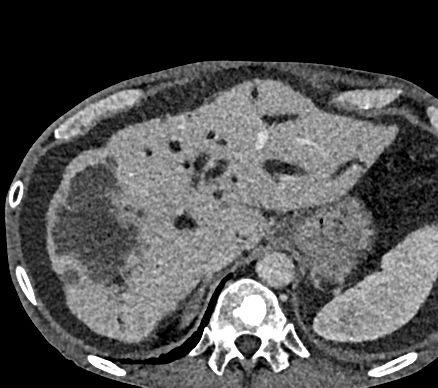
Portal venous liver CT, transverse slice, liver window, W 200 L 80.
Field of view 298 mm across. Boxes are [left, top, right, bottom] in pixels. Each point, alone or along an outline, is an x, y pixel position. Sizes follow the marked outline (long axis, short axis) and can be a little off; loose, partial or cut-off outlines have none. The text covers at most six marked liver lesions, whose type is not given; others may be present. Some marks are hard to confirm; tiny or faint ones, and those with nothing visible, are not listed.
- Findings: One marked liver lesion appears as two separate parts on this slice. (1a) Lobulated hypoattenuating, poorly enhancing part in the right hepatic lobe, 8.7 x 6.3 cm overall, within [50, 157, 143, 284]. (1b) Round hypoattenuating, poorly enhancing part, 1.3 x 1.1 cm, in the right lobe, toward the back, within [62, 269, 81, 284].
- Appearance: Part 1a is hypoattenuating to the liver parenchyma by about 55 HU (40 versus 95 HU). It could be a cluster of lesions or two adjacent lesions that have merged.